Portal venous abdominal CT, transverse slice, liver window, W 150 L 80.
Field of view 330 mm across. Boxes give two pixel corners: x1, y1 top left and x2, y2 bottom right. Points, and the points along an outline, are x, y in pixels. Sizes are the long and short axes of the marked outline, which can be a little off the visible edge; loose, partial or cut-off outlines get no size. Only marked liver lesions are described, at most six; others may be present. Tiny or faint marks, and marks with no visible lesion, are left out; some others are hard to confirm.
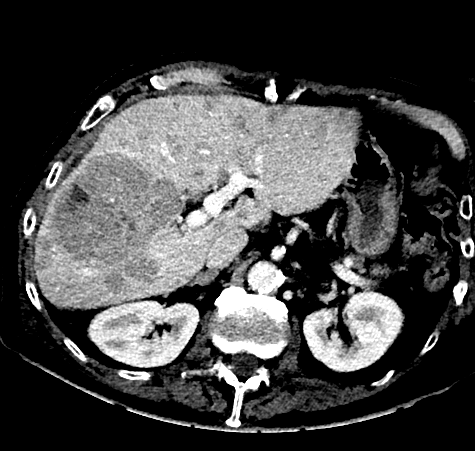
- Findings: Lobulated hypoattenuating lesion mostly in the right hepatic lobe, about 96 by 91 mm overall.
- Appearance: Its attenuation is about 85 HU; the adjacent liver is about 110 HU. It may consist of adjoining lesions.
- Position: Its bounding box is x1=52 y1=155 x2=182 y2=291.
- Impression: Lobulated hypoattenuating lesion mostly in the right hepatic lobe, 9.6 cm on this slice.